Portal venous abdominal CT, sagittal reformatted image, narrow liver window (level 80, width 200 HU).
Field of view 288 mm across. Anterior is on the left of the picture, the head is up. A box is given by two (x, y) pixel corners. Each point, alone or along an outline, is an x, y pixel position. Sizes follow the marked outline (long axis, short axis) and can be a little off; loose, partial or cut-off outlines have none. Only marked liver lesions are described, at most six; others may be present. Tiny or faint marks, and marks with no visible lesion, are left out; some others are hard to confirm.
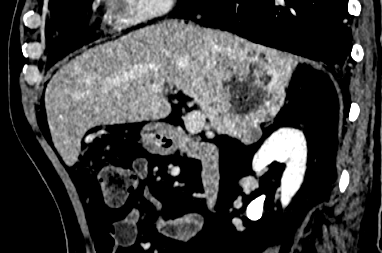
One marked liver lesion appears as three separate parts on this plane. (1a) Hypoattenuating part mainly in the right lobe, at (242, 91). (1b) Hypoattenuating part, in the right liver lobe, subcapsular, at (249, 132). (1c) Hypoattenuating part, 5 mm, in the right liver lobe, within (250, 52)-(255, 56). Part 1a is hypoattenuating to the liver parenchyma by about 50 HU (60 versus 110 HU). It enhances only in part, measuring from about 20 to 105 HU. It may consist of adjoining lesions.